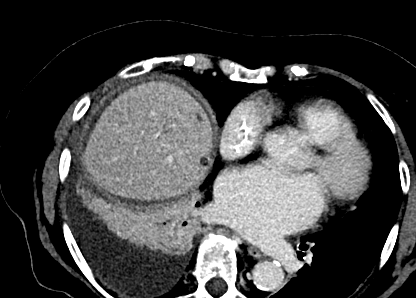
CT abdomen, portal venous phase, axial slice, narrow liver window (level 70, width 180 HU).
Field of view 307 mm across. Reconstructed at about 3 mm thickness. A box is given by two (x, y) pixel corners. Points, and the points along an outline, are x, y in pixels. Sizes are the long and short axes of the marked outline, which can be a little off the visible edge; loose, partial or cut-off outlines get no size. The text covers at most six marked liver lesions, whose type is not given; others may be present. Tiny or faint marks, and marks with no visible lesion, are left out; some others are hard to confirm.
- Findings: A hypoattenuating lesion is seen in the liver; it measures about 7 mm on this slice. At this size it is too small to characterize.
- Position: It lies within (200, 157)-(208, 165).
- Impression: Hypoattenuating lesion, 7 mm, in the liver.